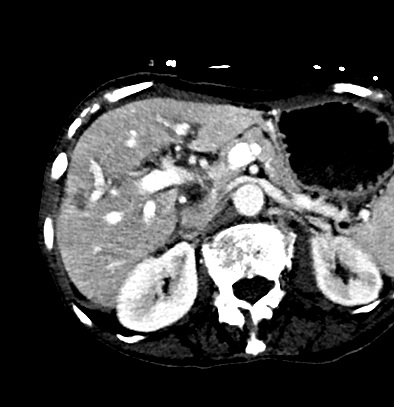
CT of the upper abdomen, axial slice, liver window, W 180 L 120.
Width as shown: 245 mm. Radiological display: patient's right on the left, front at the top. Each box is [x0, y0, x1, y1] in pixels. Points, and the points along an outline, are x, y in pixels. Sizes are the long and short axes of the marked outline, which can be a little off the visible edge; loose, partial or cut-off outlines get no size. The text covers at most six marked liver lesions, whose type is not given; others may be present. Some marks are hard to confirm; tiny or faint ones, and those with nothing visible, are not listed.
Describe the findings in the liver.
Round hypoattenuating lesion in the liver, about 10 by 9 mm.
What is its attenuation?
Its attenuation is about 100 HU; the adjacent liver is about 140 HU.
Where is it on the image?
It lies within [73, 193, 87, 208].